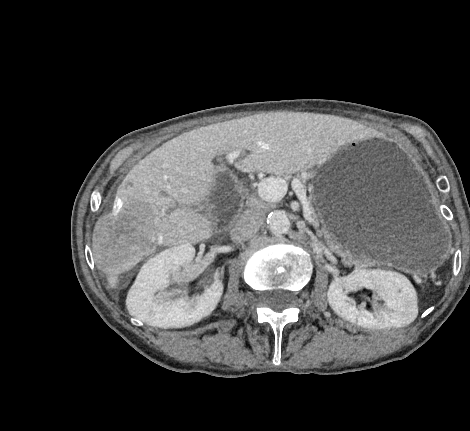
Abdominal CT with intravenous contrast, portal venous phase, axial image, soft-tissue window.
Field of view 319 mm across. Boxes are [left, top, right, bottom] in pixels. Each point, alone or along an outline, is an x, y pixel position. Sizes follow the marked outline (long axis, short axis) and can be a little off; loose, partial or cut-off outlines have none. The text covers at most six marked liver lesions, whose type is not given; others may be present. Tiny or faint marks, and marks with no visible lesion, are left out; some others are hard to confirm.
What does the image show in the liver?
There is a hypoattenuating lesion in the right hepatic lobe, measuring about 50 x 36 mm.
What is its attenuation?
Its attenuation is about 80 HU; the adjacent liver is about 110 HU.
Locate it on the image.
Location on the image: [95, 198, 156, 262].